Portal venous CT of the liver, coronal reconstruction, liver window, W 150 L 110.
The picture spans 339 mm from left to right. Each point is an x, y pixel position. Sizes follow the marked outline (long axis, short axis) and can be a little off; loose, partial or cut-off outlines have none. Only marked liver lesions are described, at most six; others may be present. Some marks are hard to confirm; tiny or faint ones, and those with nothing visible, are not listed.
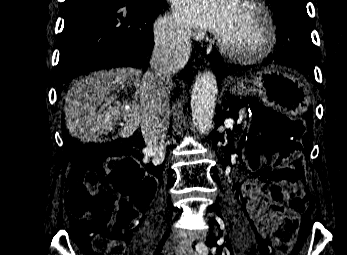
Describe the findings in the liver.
There is a hypoattenuating, poorly enhancing focal lesion in the right hepatic lobe.
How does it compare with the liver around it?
It is hypoattenuating to the liver parenchyma by about 45 HU (55 versus 100 HU).
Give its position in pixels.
Location on the image: (124, 94).